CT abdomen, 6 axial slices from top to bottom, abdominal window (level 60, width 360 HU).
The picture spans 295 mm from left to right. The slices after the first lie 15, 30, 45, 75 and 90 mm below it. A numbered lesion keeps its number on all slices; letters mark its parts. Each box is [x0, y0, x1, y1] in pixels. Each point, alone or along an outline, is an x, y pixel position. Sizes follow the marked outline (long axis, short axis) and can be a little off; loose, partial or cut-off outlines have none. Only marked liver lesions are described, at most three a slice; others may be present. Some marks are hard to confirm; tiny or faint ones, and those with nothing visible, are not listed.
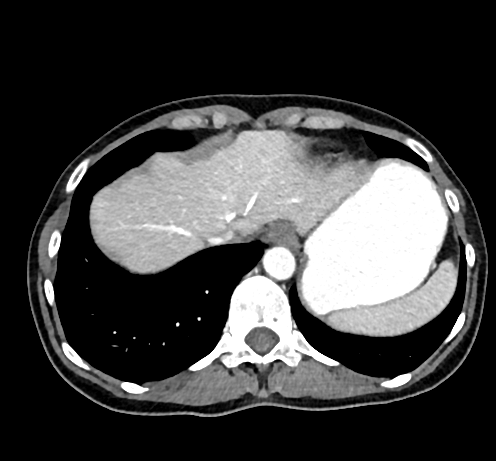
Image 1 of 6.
No liver lesion is outlined on this slice. The liver measures about 150 HU.
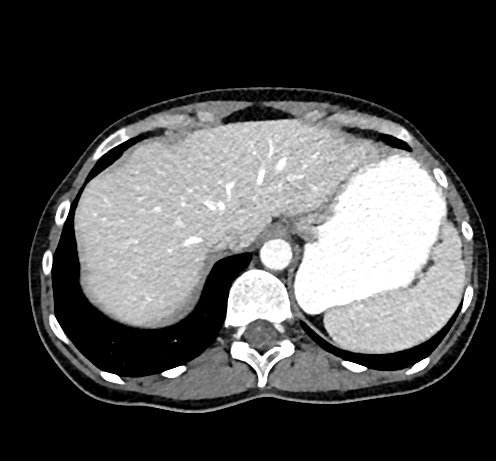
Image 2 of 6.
No marked lesion here. Liver attenuation is about 150 HU.
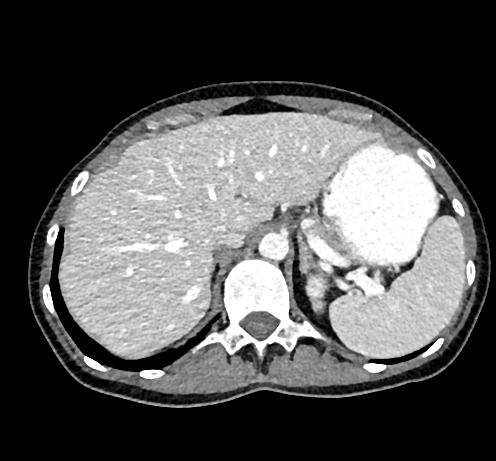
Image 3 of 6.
No marked lesion here. The liver measures about 150 HU.
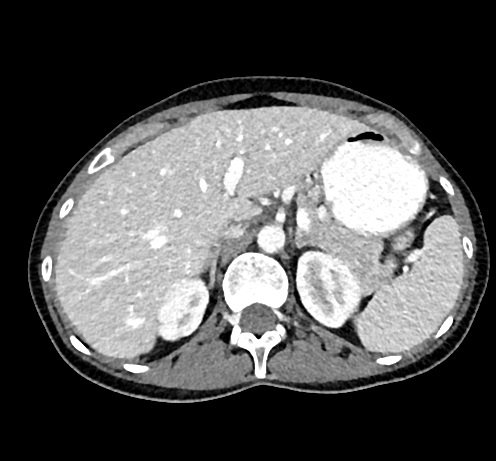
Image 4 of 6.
No liver lesion is outlined on this slice. Liver attenuation is about 155 HU.
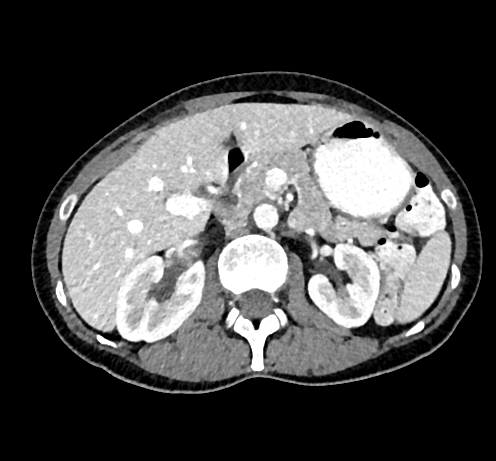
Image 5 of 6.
No focal liver lesion is marked on this slice. The liver measures about 160 HU.
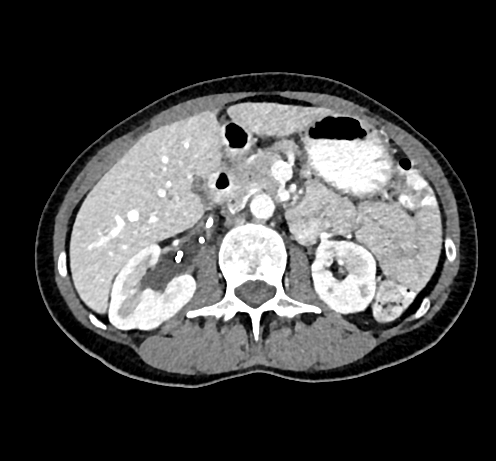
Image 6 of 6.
No marked lesion here. Liver attenuation is about 160 HU.
IMPRESSION: No liver lesion was marked on any slice.